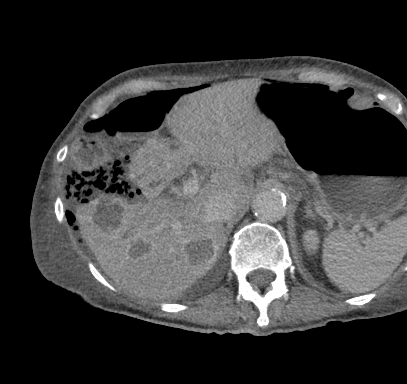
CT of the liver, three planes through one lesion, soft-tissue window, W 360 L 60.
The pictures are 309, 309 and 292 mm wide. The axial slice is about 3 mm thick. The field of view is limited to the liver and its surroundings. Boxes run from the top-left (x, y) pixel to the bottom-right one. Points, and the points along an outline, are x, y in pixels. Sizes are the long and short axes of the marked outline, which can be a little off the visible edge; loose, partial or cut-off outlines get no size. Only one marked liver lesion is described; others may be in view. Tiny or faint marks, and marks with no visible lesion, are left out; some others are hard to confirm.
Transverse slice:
This slice shows a round hypoattenuating lesion in the right liver lobe, about 24 x 22 mm. It measures about 25 HU against about 70 HU in the liver around it. Outline: 103,199 109,199 117,203 122,208 122,217 120,224 115,228 104,230 94,221 93,216 95,208 97,204.
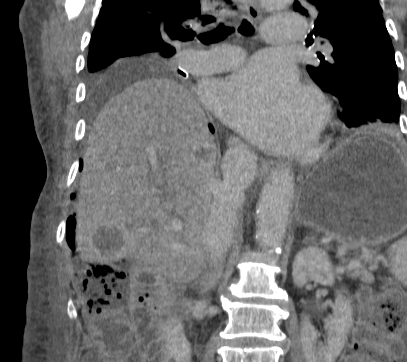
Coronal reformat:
23 x 22 mm. Outline: 101,226 114,226 115,228 120,230 122,234 122,244 120,248 115,252 102,253 94,244 94,234.
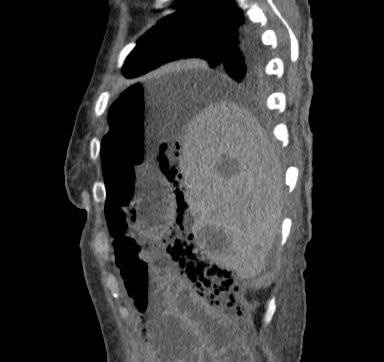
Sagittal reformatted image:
27 x 22 mm. Its outline runs through 206,225 220,226 225,230 230,240 228,249 225,252 210,253 206,250 206,243 200,241 198,236 198,230 202,226.
Impression: The lesion spans 24 mm transverse, 25 mm anteroposterior and 22 mm craniocaudal, volume about 6.3 mL.